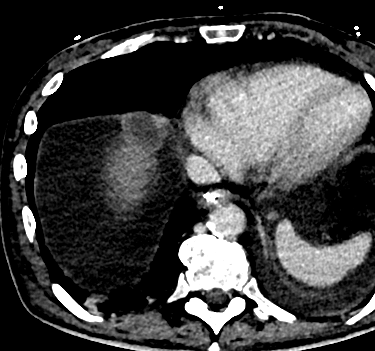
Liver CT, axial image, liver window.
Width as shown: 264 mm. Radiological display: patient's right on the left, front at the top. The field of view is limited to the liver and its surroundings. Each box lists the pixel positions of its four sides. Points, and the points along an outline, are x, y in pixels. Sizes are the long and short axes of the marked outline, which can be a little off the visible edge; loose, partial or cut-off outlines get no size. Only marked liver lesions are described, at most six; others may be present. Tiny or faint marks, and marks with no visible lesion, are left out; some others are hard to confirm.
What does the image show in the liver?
This slice shows an ovoid lesion in the liver, subcapsular, about 30 by 23 mm.
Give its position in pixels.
Its outline runs through (134, 112) (143, 112) (150, 115) (162, 128) (163, 135) (159, 142) (154, 146) (147, 148) (140, 147) (133, 142) (126, 132) (124, 121) (128, 115).